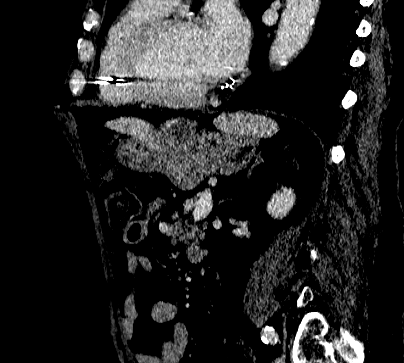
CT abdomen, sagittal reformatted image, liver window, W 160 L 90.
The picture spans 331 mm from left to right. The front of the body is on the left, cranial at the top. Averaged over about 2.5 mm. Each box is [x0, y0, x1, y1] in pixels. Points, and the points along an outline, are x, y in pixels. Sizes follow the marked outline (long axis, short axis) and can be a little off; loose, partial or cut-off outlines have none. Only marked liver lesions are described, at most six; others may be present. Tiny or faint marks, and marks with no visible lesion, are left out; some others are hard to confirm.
A faintly hypoattenuating lesion is seen in the left lobe, subcapsular. It is hypoattenuating to the liver parenchyma by about 15 HU (60 versus 75 HU). Its attenuation is heterogeneous, from about 30 to 85 HU. Position: (176, 135).